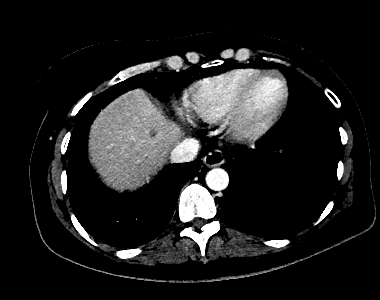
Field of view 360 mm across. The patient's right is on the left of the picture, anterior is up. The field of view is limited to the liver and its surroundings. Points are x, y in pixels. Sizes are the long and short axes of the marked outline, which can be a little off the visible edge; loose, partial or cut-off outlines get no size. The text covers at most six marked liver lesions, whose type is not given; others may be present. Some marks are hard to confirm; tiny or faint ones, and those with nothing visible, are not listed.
CT of the upper abdomen, portal venous phase, axial image, liver window.
FINDINGS: Hypoattenuating focal lesion in the liver, about 8 mm. It is too small to characterize. Position: (152, 133).
Summary: Hypoattenuating focal lesion in the liver, up to 8 mm here.